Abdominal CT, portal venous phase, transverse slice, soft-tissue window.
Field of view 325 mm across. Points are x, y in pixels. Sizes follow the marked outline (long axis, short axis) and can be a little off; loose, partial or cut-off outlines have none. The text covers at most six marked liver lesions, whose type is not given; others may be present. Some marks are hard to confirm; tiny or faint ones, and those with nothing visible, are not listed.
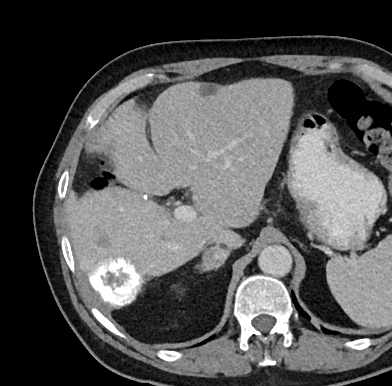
Findings: Three focal liver lesions are marked on this slice. (1) Rounded hyperattenuating lesion in the right liver lobe, posteriorly, subcapsular, at (117, 281). This slice passes near its lower end. (2) 15 by 12 mm hypoattenuating focal lesion in the left hepatic lobe, abutting the liver capsule, at (208, 89). (3) Hypoattenuating focal lesion, 13 by 11 mm, in the right lobe, at (103, 241). Lesion 1's attenuation is about 235 HU; the adjacent liver is about 100 HU. Its attenuation is heterogeneous. It contains markedly hyperattenuating material (over 300 HU).
IMPRESSION: Three liver lesions in both lobes on this slice.